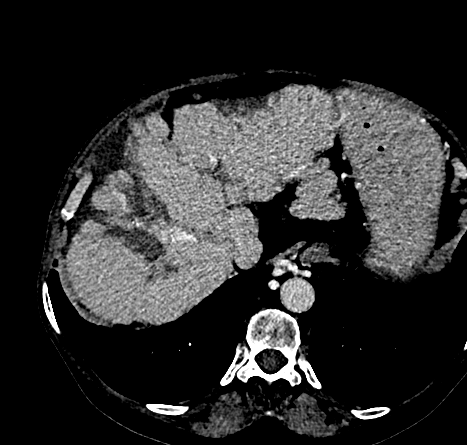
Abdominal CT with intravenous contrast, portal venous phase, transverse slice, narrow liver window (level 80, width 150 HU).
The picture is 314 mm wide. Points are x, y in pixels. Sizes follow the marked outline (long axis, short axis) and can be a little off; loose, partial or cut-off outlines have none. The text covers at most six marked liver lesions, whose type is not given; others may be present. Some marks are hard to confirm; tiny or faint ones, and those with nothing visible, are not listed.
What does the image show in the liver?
This slice shows at least two marked liver lesions. (1) Lobulated poorly enhancing, hypoattenuating mass lesion, 4.1 x 1.7 cm overall, in the right lobe, at (141, 242). (2) Hypoattenuating lesion in the right hepatic lobe, at (169, 268).
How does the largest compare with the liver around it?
Lesion 1 is hypoattenuating to the liver parenchyma by about 45 HU (40 versus 85 HU). It may consist of adjoining lesions.